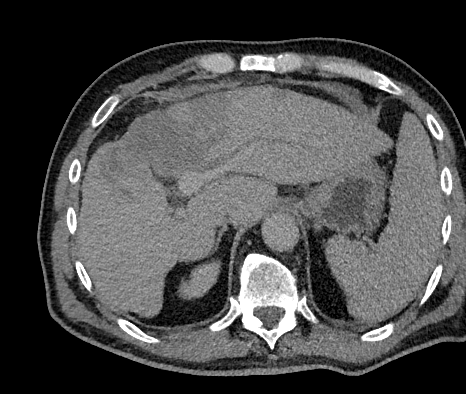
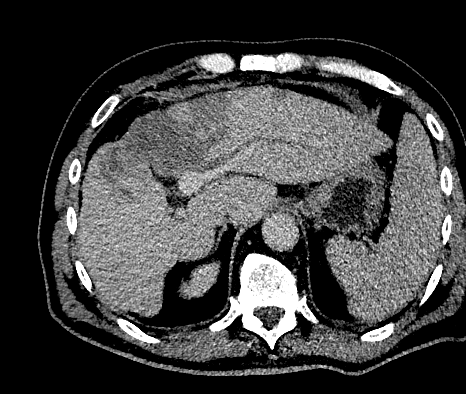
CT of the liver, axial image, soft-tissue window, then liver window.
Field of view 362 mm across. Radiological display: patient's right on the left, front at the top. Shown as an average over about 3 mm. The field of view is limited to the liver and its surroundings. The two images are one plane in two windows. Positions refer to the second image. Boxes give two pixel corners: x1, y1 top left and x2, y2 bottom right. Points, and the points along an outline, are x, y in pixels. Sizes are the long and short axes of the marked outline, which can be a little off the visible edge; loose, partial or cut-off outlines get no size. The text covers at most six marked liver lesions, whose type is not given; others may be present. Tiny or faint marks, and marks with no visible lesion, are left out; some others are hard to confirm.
{"findings": "This slice shows at least two marked areas that join into one lesion outside it. (1a) Large lobulated hypoattenuating part in the liver, at (170, 147). (1b) Hypoattenuating part, in the right lobe, at (127, 192).", "appearance": "Part 1a is hypoattenuating to the liver parenchyma by about 20 HU (50 versus 70 HU). Its outline is notched, as when neighboring lesions touch."}